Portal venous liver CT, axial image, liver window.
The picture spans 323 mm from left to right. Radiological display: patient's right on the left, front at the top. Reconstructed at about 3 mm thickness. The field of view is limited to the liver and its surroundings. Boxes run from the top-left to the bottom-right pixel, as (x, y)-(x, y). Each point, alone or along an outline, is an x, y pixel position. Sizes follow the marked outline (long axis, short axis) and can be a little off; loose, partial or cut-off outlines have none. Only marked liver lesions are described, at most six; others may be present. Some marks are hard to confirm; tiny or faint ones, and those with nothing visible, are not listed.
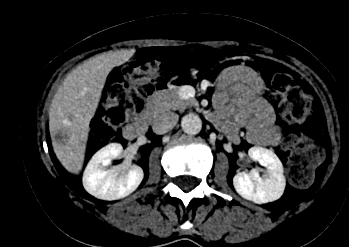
This slice shows a round hypoattenuating lesion in the right hepatic lobe, about 1.5 x 1.5 cm. It measures about 80 HU against about 110 HU in the liver around it. Its bounding box is (54, 129)-(69, 144).